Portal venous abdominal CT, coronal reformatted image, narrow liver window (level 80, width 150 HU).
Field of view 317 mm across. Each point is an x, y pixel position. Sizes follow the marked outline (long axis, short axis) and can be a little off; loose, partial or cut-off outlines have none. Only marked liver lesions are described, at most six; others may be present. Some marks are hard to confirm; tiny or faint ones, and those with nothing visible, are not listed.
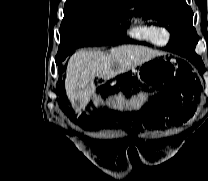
This plane shows three marked liver lesions. (1) Rounded hypoattenuating lesion, 16 by 16 mm, in the left lobe, at (115, 66). (2) Hypoattenuating lesion, 14 by 11 mm, in the liver, at (76, 103). (3) Hypoattenuating lesion, in the left hepatic lobe, at (108, 52). This plane passes near its edge. Lesion 1 is hypoattenuating to the liver parenchyma by about 25 HU (70 versus 95 HU).